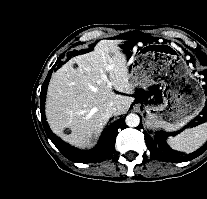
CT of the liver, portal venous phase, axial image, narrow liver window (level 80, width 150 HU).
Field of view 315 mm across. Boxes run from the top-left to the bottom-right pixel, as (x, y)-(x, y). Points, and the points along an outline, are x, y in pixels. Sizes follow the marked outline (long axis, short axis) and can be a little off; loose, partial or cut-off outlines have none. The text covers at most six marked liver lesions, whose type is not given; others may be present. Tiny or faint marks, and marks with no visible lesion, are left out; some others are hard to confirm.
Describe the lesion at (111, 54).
Hypoattenuating lesion in the left liver lobe, about 10 by 9 mm. It is hypoattenuating to the liver parenchyma by about 30 HU (90 versus 120 HU).
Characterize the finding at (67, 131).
Rounded hypoattenuating lesion in the right hepatic lobe, posteriorly, about 13 by 11 mm. Its attenuation is about 35 HU; the adjacent liver is about 105 HU. It is well defined.
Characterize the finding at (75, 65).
Hypoattenuating lesion in the liver, about 9 mm.